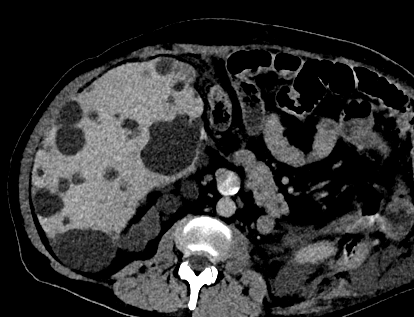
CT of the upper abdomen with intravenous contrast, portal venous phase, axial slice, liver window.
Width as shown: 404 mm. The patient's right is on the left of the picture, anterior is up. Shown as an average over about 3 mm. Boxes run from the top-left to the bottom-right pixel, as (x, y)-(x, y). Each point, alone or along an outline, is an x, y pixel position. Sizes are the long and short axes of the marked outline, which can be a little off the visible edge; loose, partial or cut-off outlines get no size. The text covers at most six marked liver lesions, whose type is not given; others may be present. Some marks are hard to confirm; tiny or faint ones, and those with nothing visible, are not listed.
Findings: There are at least 13 marked areas on this slice; they are parts of at least six liver lesions. (1a) Large hypoattenuating part, in the liver, subcapsular, at (174, 145). This slice passes near its lower end. (1b) Large oval hypoattenuating part in the right liver lobe, at (68, 246). This slice passes near its lower end. (1c) Hypoattenuating part in the right lobe, at (70, 139). This slice passes near its lower end. (2a) 29 by 26 mm hypoattenuating part in the right liver lobe, outline (40, 188) (46, 188) (49, 191) (50, 194) (57, 197) (61, 202) (60, 208) (55, 210) (50, 215) (47, 216) (40, 215) (36, 210) (35, 198) (37, 195) (37, 191). (1d) Hypoattenuating part, in the left liver lobe, at (166, 65). This slice passes near its lower end. (2b) Lobulated hypoattenuating part, 27 by 13 mm overall, in the right lobe, outline (76, 173) (79, 173) (83, 177) (84, 179) (83, 182) (78, 184) (71, 183) (66, 190) (60, 191) (58, 188) (58, 181) (61, 178) (70, 179). Part 1a's attenuation is about 10 HU; the adjacent liver is about 80 HU. Its margin is well defined.
Conclusion: Multiple liver lesions in both lobes. All are hypoattenuating to the liver.